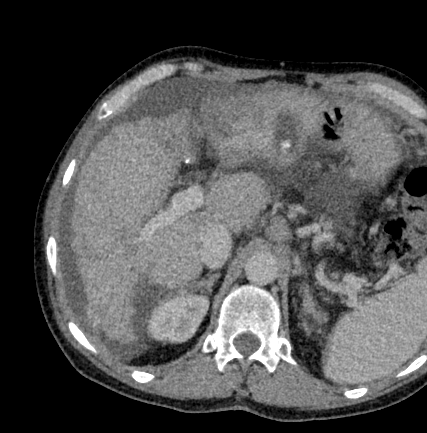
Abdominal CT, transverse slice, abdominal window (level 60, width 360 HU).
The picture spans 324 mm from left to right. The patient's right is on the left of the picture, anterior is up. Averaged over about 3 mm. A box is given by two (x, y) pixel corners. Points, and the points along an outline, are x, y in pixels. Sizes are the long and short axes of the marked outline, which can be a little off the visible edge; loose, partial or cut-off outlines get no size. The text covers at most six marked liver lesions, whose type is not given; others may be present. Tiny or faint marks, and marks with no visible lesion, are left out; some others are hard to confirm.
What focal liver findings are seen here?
Two marked liver lesions are seen on this slice. (1) Ovoid heterogeneous mass lesion, 3.0 x 2.0 cm, in the left lobe, within (274, 111)-(299, 150). (2) Hypoattenuating lesion in the left hepatic lobe, at (220, 126). This slice passes near its lower end.
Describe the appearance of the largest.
Lesion 1's attenuation is heterogeneous, from about 5 to 115 HU.